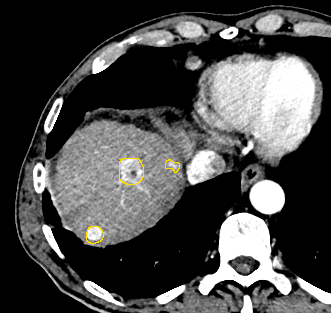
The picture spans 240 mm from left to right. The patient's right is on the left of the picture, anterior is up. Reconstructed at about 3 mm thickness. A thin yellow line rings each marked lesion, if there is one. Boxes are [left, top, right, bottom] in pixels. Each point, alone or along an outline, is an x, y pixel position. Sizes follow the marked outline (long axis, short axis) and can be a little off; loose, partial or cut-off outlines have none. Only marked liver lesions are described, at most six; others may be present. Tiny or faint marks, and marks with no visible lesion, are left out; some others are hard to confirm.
CT abdomen, axial image, narrow liver window (level 60, width 180 HU).
This slice shows three marked liver lesions. (1) 20 by 19 mm round hyperattenuating lesion in the right liver lobe, at (131, 171). (2) 12 by 12 mm hyperattenuating lesion in the right hepatic lobe, toward the back, at (94, 234). (3) 10 by 6 mm hyperattenuating lesion in the right liver lobe, at (169, 164). Lesion 1 measures about 110 HU against about 75 HU in the liver around it.